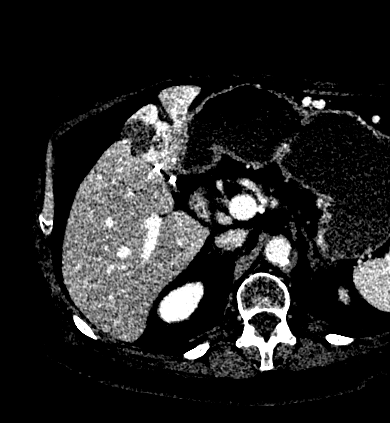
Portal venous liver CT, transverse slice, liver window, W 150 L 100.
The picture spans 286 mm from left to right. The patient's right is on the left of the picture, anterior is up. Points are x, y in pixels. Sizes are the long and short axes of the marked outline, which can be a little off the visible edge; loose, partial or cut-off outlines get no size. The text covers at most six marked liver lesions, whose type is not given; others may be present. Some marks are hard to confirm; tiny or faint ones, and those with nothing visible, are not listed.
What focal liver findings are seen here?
Hypoattenuating mass lesion mostly in the right hepatic lobe, abutting the liver capsule, about 3.2 x 2.7 cm.
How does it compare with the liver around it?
Its attenuation is about 60 HU; the adjacent liver is about 125 HU. It enhances only in part, measuring from about 35 to 105 HU. It is well circumscribed.